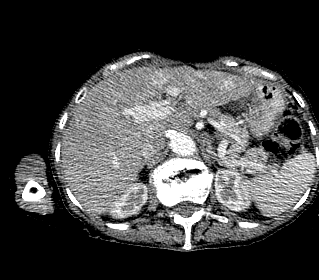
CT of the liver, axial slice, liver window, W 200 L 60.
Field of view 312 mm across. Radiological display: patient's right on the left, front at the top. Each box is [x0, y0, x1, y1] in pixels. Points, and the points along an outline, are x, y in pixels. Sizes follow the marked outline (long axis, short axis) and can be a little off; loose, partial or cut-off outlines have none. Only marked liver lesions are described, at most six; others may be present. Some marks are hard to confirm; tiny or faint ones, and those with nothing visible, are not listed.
FINDINGS: A hyperattenuating lesion is seen in the liver; it measures about 1.4 x 1.2 cm on this slice. It measures about 90 HU against about 70 HU in the liver around it. Position: [151, 73, 164, 84].
Conclusion: Hyperattenuating lesion in the liver, up to 1.4 cm here.